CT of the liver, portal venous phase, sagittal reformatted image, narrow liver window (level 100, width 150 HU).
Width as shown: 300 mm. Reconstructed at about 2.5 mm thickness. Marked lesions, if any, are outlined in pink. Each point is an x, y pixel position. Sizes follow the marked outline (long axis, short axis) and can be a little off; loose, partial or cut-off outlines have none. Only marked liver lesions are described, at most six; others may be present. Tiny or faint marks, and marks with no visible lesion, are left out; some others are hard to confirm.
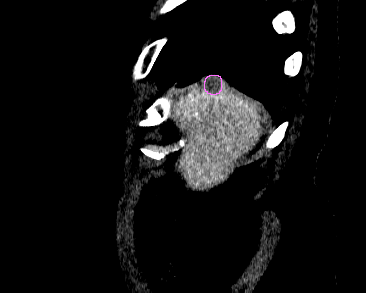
- Findings: This plane shows a rounded hypoattenuating focal lesion in the liver, subcapsular, about 1.6 x 1.4 cm.
- Appearance: It is hypoattenuating to the liver parenchyma by about 45 HU (70 versus 115 HU).
- Impression: Rounded hypoattenuating focal lesion, 1.6 cm, in the liver.